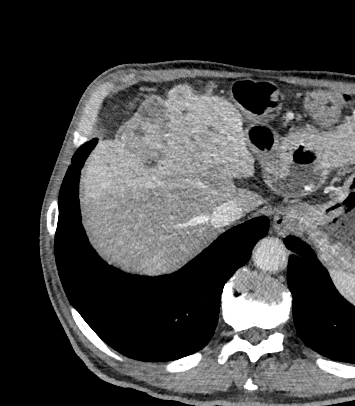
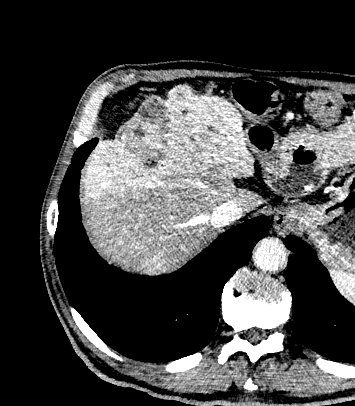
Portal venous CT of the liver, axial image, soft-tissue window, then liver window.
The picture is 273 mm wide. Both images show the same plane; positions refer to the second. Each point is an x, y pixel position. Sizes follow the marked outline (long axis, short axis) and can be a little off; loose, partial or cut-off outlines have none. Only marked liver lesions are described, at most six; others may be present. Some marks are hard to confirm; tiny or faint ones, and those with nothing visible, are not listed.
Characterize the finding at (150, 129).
Hypoattenuating mass lesion in the liver. It measures about 70 HU against about 95 HU in the liver around it. It is partially enhancing, ranging from about 25 to 110 HU.
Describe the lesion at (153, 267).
Faintly hyperattenuating focal lesion in the right liver lobe. Its attenuation is about 90 HU; the adjacent liver is about 75 HU.
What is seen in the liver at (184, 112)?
Hypoattenuating lesion in the liver, about 0.4 cm. It is too small to characterize.